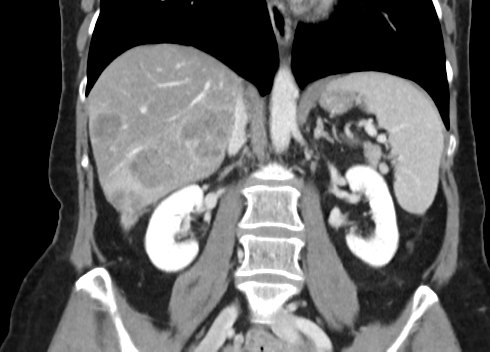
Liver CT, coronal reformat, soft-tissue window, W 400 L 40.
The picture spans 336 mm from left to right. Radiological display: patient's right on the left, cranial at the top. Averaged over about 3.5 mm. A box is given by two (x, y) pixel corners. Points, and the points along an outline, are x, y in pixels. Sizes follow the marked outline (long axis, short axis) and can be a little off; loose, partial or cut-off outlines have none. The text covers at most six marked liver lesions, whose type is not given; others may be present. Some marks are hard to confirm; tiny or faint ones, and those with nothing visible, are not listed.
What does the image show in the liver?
There are at least four marked areas on this plane; they are parts of at least three liver lesions. (1) Round hypoattenuating mass lesion, 3.8 x 3.2 cm, in the liver, within (182, 109)-(232, 155). (2a) 3.3 x 3.1 cm rounded hypoattenuating part in the right hepatic lobe, within (128, 147)-(173, 189). (2b) 2.6 x 2.3 cm heterogeneous part in the right hepatic lobe, within (109, 190)-(146, 224). (3) Hypoattenuating focal lesion, 2.3 x 2.2 cm, in the right liver lobe, within (91, 114)-(121, 142).
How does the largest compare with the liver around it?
Lesion 1's attenuation is about 80 HU; the adjacent liver is about 105 HU.